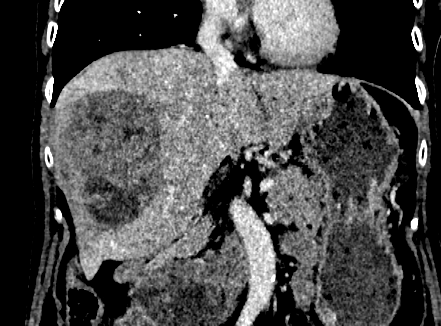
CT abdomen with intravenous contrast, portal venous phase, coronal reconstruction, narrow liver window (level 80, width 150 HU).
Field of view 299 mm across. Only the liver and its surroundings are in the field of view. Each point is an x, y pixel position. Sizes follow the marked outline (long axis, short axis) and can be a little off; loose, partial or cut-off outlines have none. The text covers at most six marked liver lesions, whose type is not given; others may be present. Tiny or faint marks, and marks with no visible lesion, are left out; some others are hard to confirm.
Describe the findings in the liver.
Poorly enhancing, hypoattenuating mass lesion in the right hepatic lobe, about 95 by 65 mm.
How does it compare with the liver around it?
Its attenuation is about 60 HU; the adjacent liver is about 90 HU.